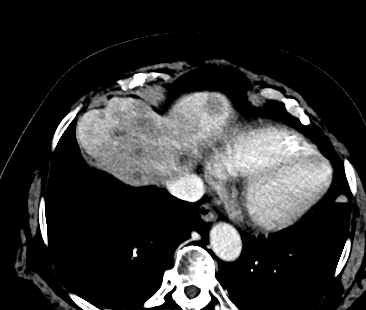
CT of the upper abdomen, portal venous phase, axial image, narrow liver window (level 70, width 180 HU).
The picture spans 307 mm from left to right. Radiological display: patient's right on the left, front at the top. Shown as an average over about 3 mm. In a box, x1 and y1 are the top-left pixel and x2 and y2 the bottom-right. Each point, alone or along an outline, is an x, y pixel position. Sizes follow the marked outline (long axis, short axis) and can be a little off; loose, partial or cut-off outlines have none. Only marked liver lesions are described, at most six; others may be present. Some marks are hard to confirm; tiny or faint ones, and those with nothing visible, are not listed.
- Findings: This slice shows at least six marked areas, which belong to at least five liver lesions. (1a) Lobulated part with heterogeneous enhancement in the liver, at (142, 121). It is larger on the slices below. (1b) Round hypoattenuating part in the left liver lobe, at (216, 105). It is larger on the slices below. (2) Rounded hypoattenuating, poorly enhancing lesion, 18 x 15 mm, in the left lobe, within x1=175 y1=150 x2=194 y2=168. (3) 13 x 10 mm poorly enhancing, hypoattenuating lesion in the liver, within x1=112 y1=127 x2=126 y2=137. (4) 8 mm hypoattenuating lesion in the liver, within x1=132 y1=171 x2=141 y2=179. (5) Hypoattenuating lesion in the liver, at (138, 151). Lesion 4 is too small to characterize.
- Appearance: Part 1a may consist of adjoining lesions.
- Impression: Multiple liver lesions.